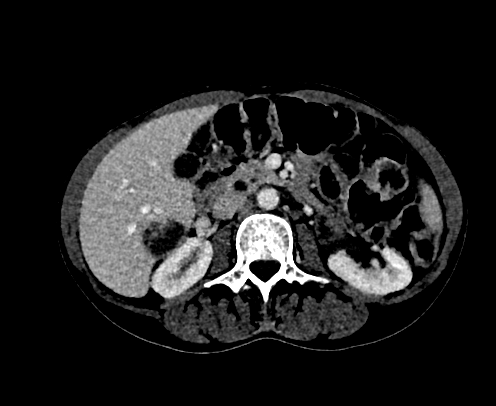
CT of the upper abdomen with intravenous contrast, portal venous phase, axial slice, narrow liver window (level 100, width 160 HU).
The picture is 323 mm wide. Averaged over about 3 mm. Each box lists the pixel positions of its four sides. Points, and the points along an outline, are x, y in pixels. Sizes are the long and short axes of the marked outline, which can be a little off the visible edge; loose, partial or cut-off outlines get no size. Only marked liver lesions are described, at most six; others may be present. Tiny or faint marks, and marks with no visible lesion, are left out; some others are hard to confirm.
Findings: Hypoattenuating lesion in the right lobe, about 2.9 x 2.3 cm. Its attenuation is about 40 HU; the adjacent liver is about 115 HU. It is partially enhancing. Its margin is well defined. Position: left=143, top=220, right=184, bottom=255.
IMPRESSION: Hypoattenuating lesion in the right lobe, up to 2.9 cm here.